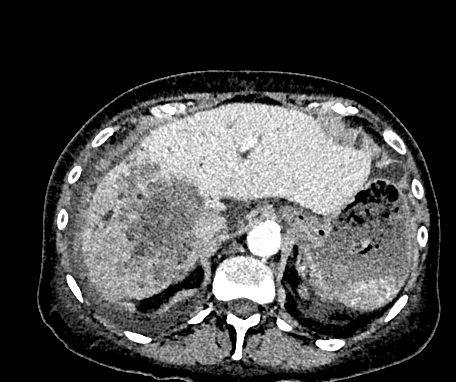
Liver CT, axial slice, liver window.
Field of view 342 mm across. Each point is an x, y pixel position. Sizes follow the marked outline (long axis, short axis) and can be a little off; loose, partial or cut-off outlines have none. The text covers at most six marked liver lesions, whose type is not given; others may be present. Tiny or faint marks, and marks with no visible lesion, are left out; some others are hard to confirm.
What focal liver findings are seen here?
A large hypoattenuating lesion is seen mostly in the right hepatic lobe.
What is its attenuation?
It is hypoattenuating to the liver parenchyma by about 25 HU (45 versus 70 HU).
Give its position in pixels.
Location on the image: (159, 213).